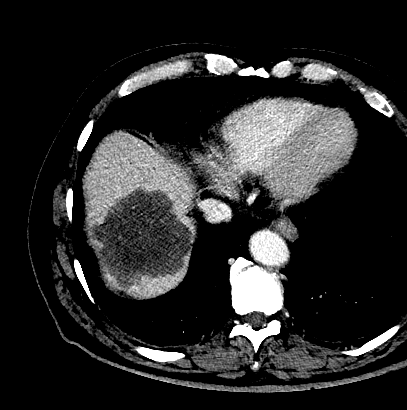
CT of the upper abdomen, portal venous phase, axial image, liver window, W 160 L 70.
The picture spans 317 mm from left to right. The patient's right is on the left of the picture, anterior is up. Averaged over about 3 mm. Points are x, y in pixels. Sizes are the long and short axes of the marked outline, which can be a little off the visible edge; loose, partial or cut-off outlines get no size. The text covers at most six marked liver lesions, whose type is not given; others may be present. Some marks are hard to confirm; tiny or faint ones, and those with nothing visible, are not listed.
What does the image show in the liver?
There is a large hypoattenuating mass lesion in the right hepatic lobe.
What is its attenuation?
Its attenuation is about 25 HU; the adjacent liver is about 95 HU. It is well circumscribed.
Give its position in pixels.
It lies at (148, 239).